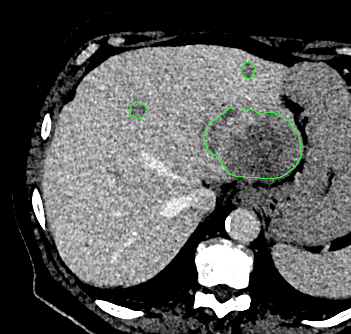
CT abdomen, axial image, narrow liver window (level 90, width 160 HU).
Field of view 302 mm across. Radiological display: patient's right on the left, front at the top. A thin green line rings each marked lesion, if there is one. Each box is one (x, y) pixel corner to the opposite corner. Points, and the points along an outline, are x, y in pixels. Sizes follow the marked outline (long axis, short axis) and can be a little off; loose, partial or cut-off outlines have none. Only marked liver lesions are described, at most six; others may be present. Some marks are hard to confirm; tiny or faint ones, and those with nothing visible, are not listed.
Description: Three focal liver lesions are marked on this slice. (1) Oval hypoattenuating mass lesion, 8.5 x 5.8 cm, in the left liver lobe, at (249, 144). (2) Rounded hypoattenuating lesion, 1.4 x 1.3 cm, in the liver, at (137, 110). (3) 1.3 x 1.0 cm oval hypoattenuating lesion in the left liver lobe, at (248, 69). Lesion 1 measures about 75 HU against about 100 HU in the liver around it.
Impression: Three liver lesions, the largest 8.5 cm on this slice. All are hypoattenuating to the liver.